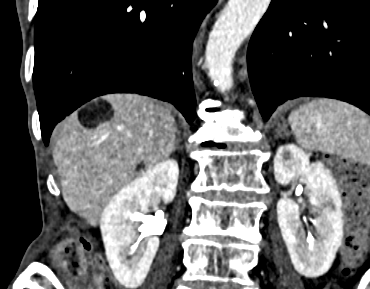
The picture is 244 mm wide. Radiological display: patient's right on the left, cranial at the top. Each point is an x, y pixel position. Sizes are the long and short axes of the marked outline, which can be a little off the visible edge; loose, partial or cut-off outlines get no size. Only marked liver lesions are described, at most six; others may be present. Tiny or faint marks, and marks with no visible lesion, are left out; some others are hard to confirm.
Portal venous liver CT, coronal reconstruction, liver window.
- Findings: This plane shows two marked liver lesions. (1) 2.4 x 1.8 cm oval hypoattenuating lesion in the right liver lobe, subcapsular, at (92, 114). (2) Hypoattenuating lesion, 0.7 cm, in the right liver lobe, at (140, 166). Lesion 2 is too small to characterize.
- Appearance: Lesion 1 is hypoattenuating to the liver parenchyma by about 95 HU (25 versus 120 HU). Its margin is well defined.
- Impression: Two liver lesions in the right lobe, the largest 2.4 cm on this plane.